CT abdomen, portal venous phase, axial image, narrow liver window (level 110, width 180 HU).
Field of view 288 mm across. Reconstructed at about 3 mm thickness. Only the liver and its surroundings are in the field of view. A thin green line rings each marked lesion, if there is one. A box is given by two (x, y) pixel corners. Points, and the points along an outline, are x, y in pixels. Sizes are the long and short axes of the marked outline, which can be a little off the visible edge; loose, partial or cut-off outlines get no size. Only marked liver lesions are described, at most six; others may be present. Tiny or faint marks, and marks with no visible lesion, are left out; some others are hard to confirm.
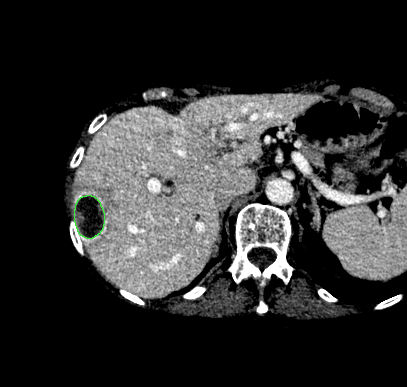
FINDINGS: A hypoattenuating lesion is seen in the right lobe; it measures about 3.0 x 2.1 cm on this slice. Its attenuation is about 30 HU; the adjacent liver is about 120 HU. It enhances only in part, measuring from about 15 to 80 HU. It is well circumscribed.
Impression: Hypoattenuating lesion, 3.0 cm, in the right lobe.